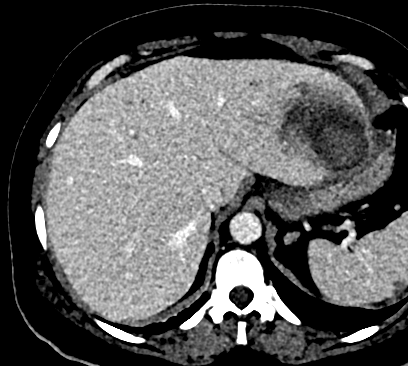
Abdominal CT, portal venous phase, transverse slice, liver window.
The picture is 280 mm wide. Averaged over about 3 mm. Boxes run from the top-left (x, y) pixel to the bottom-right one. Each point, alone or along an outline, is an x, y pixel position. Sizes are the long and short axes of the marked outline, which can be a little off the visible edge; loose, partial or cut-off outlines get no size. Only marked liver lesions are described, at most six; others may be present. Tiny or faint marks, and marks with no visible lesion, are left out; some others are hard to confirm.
There is a large hypoattenuating, poorly enhancing mass in the left hepatic lobe. It measures about 50 HU against about 105 HU in the liver around it. It lies at (338, 138).